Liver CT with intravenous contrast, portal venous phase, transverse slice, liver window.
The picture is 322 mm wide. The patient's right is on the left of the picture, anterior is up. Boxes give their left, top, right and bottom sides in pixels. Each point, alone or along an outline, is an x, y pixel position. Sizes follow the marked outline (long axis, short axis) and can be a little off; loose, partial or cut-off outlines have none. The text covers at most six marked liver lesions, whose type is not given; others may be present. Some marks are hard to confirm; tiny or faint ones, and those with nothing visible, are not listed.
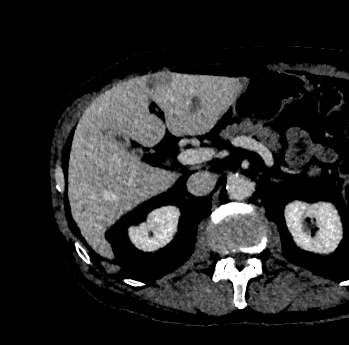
{"findings": "Three marked liver lesions are seen on this slice. (1) Hypoattenuating lesion in the liver, at (155, 84). It is larger on the slices above. (2) 14 x 11 mm hypoattenuating focal lesion in the left lobe, within left=189, top=97, right=201, bottom=111. (3) 6 mm hypoattenuating lesion in the left hepatic lobe, abutting the liver capsule, within left=239, top=78, right=244, bottom=83. Lesion 3 is too small to characterize.", "appearance": "Lesion 1 measures about 85 HU against about 110 HU in the liver around it.", "impression": "Three liver lesions on this slice. All are hypoattenuating to the liver."}